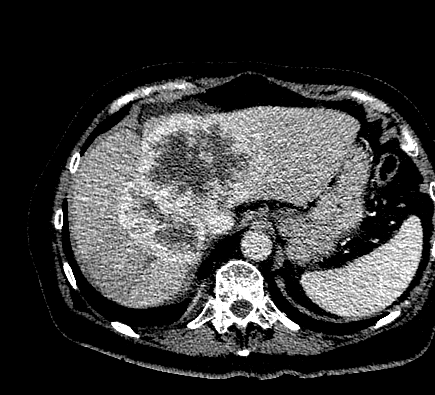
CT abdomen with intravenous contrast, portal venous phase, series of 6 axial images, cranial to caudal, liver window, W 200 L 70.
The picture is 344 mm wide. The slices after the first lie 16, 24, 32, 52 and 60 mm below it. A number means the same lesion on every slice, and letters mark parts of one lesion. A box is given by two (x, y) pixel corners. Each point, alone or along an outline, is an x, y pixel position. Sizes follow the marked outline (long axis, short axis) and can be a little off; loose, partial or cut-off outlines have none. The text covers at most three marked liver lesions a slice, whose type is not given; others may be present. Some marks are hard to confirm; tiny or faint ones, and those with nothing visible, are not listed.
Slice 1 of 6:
(1) There is a heterogeneously enhancing lesion in the liver, measuring about 118 x 84 mm. It enhances only in part, measuring from about 20 to 135 HU. It lies within (121, 117)-(246, 262).
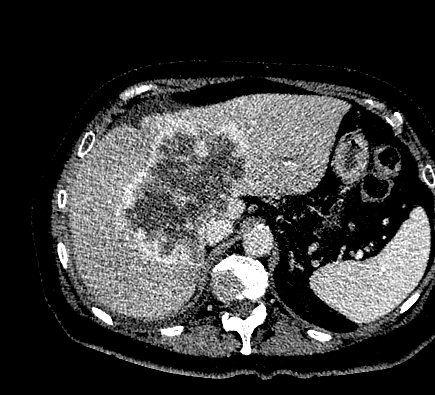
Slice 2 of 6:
(1) A large hypoattenuating lesion is seen in the liver. It measures about 50 HU against about 95 HU in the liver around it. It enhances only in part, measuring from about 10 to 120 HU. It lies at (189, 178).
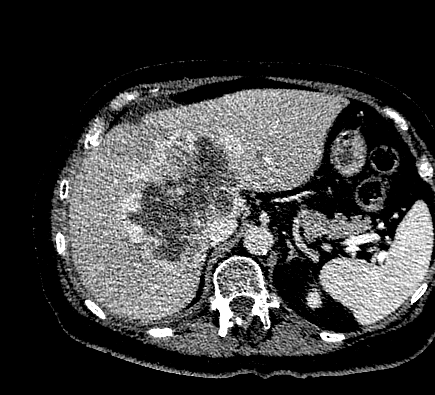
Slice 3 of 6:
(1) There is a hypoattenuating lesion in the liver, measuring about 104 x 80 mm. It is hypoattenuating to the liver parenchyma by about 45 HU (50 versus 95 HU). It is partially enhancing, ranging from about 10 to 115 HU. Position: (123, 136)-(238, 264).
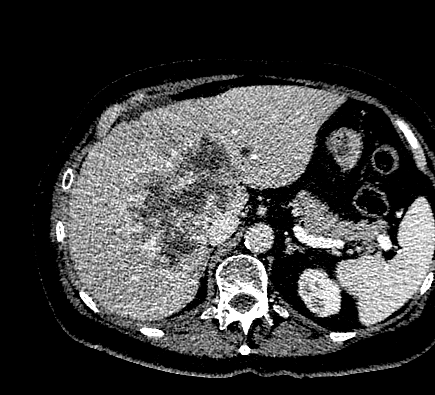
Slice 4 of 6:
(1) There is a lobulated hypoattenuating lesion in the liver, measuring about 110 x 75 mm overall. It measures about 55 HU against about 95 HU in the liver around it. It is partially enhancing, ranging from about 10 to 105 HU. Location on the image: (128, 137)-(237, 270).
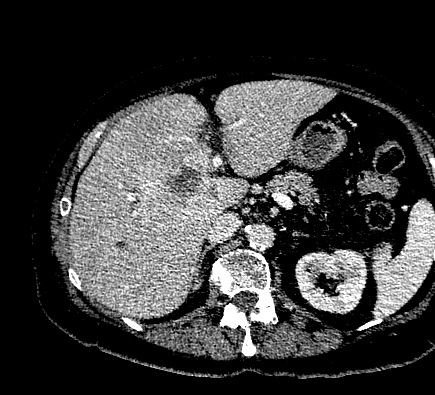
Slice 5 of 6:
(1) Poorly enhancing, hypoattenuating lesion in the liver. It is larger on the slices above. It measures about 50 HU against about 100 HU in the liver around it. Location on the image: (185, 184).
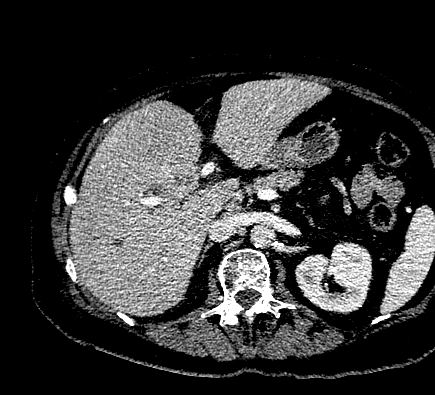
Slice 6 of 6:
(1) A hypoattenuating lesion is seen in the liver. It is larger on the slices above. Its attenuation is about 65 HU; the adjacent liver is about 95 HU. Position: (187, 180).
Summary: These slices show one marked liver lesion in both lobes.